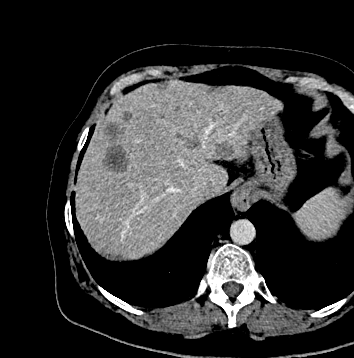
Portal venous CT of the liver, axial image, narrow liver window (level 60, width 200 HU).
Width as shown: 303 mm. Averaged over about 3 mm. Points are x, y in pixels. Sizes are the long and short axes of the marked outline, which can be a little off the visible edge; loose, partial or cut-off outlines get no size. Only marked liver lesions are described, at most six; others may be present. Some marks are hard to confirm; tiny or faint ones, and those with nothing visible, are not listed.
There are at least five marked areas on this slice; they are parts of at least four liver lesions. (1) Hypoattenuating, poorly enhancing focal lesion, 24 by 22 mm, in the right hepatic lobe, at (115, 159). (2a) Rounded poorly enhancing, hypoattenuating part, 16 by 14 mm, in the right lobe, anteriorly, at (113, 131). (3) 16 by 13 mm poorly enhancing, hypoattenuating focal lesion in the left liver lobe, at (224, 150). (4) Oval hypoattenuating lesion, 12 by 9 mm, in the liver, at (194, 143). (2b) Hypoattenuating part, 9 mm, in the liver, at (127, 116). Lesion 1 is hypoattenuating to the liver parenchyma by about 35 HU (40 versus 75 HU).